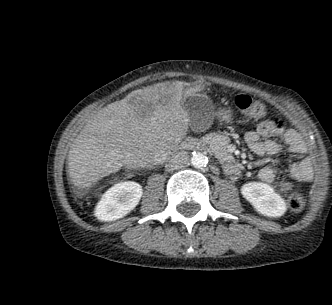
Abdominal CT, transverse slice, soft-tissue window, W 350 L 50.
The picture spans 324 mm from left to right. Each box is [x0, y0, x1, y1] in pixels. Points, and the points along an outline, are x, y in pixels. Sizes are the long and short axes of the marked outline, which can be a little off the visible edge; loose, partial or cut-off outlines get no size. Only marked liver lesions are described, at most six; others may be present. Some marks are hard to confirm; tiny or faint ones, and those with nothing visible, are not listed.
On this image: Hypoattenuating mass in the liver, about 48 by 26 mm. It is hypoattenuating to the liver parenchyma by about 25 HU (60 versus 85 HU). Position: [127, 85, 175, 118].
Conclusion: Hypoattenuating mass in the liver, 4.8 cm on this slice.